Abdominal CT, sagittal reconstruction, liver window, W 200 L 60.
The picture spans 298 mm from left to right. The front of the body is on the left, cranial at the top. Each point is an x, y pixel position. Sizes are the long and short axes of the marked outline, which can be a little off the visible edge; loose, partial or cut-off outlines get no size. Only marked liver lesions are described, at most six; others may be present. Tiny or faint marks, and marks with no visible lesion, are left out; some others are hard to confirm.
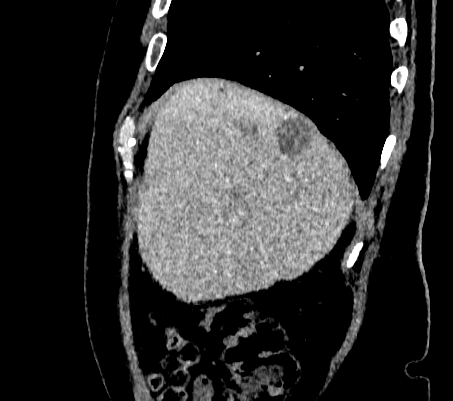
Findings: This plane shows at least four marked liver lesions. (1) 27 by 24 mm hypoattenuating focal lesion in the right liver lobe, posteriorly, at (294, 135). (2) Hypoattenuating lesion in the right liver lobe, at (250, 129). (3) Hypoattenuating lesion, 5 mm, in the right lobe, at (234, 195). (4) Hypoattenuating lesion in the right liver lobe, at (222, 89). Only its margin lies in this plane. Lesion 3 is too small to characterize. Lesion 1 is hypoattenuating to the liver parenchyma by about 40 HU (45 versus 85 HU).
Conclusion: Multiple liver lesions in the right lobe, up to 2.7 cm here. All are hypoattenuating to the liver.